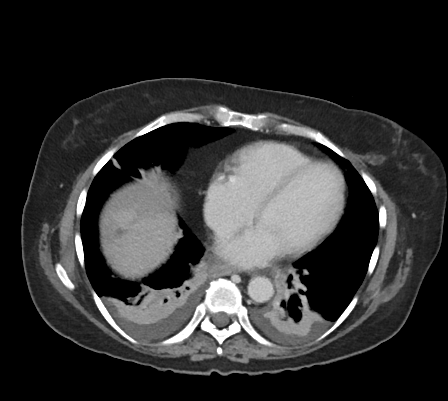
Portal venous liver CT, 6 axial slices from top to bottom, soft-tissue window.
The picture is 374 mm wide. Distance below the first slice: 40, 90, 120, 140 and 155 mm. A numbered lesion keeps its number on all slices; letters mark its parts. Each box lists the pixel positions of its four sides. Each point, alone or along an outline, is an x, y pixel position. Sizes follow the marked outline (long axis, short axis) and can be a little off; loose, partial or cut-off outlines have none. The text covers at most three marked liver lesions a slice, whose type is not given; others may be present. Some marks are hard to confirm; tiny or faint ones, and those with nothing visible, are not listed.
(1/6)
(1) This slice shows a hypoattenuating lesion in the right liver lobe, about 7 mm. It is too small to characterize. It lies within left=116, top=229, right=123, bottom=235.
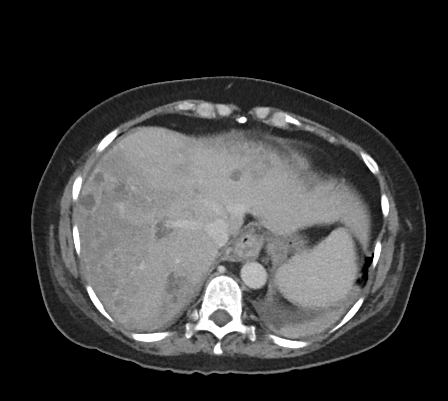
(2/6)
There are at least six marked areas on this slice; they are parts of at least four liver lesions. (2a) Large part with heterogeneous contrast enhancement, mainly in the right lobe, at (109, 184). (2b) Mildly hypoattenuating part, in the right hepatic lobe, posteriorly, at (108, 283). (3) Hypoattenuating mass lesion in the left hepatic lobe, at (262, 161). It is larger on the slices below. Part 2a enhances only in part, measuring from about 20 to 75 HU. Its outline is notched, as when neighboring lesions touch.
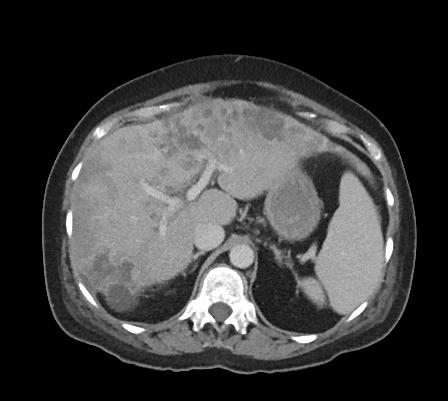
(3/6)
This slice shows at least four marked areas, which belong to at least three liver lesions. (3) Large hypoattenuating lesion, mostly in the left hepatic lobe, at (179, 135). (2a) Large lobulated hypoattenuating part, in the right hepatic lobe, subcapsular, at (114, 276). (2b) Hypoattenuating part, in the right hepatic lobe, at (92, 168). Lesion 3 measures about 55 HU against about 80 HU in the liver around it. It is partially enhancing, ranging from about 20 to 80 HU.
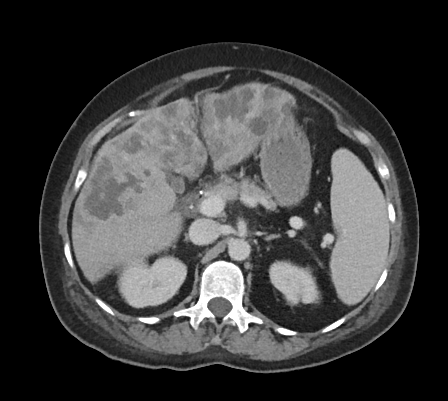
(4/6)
There are seven marked areas on this slice; they are parts of four liver lesions. (3a) Large lobulated hypoattenuating part, in the left liver lobe, abutting the liver capsule, at (268, 111). (3b) Lobulated hypoattenuating part, 59 x 50 mm overall, mainly in the left lobe, within left=141, top=101, right=204, bottom=167. (4) Hypoattenuating mass, in the right liver lobe, at (107, 194). Part 3a is hypoattenuating to the liver parenchyma by about 50 HU (40 versus 90 HU). It is partially enhancing, ranging from about 15 to 80 HU.
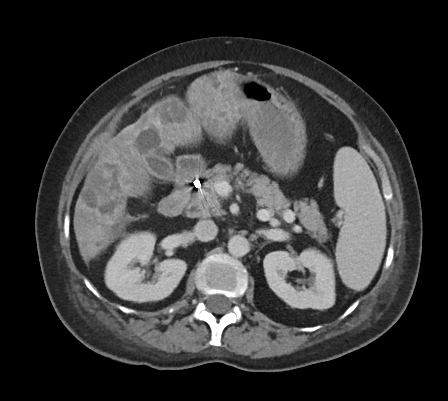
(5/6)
This slice shows at least four marked areas, which belong to at least two liver lesions. (4) Large hypoattenuating mass in the right hepatic lobe, abutting the liver capsule, at (104, 193). (3a) Hypoattenuating part, in the liver, at (148, 141). This slice passes near its lower end. (3b) Hypoattenuating part, mostly in the left hepatic lobe, at (172, 111). It is larger on the slices above. Lesion 4's attenuation is about 45 HU; the adjacent liver is about 65 HU. It enhances only in part, measuring from about 15 to 70 HU.
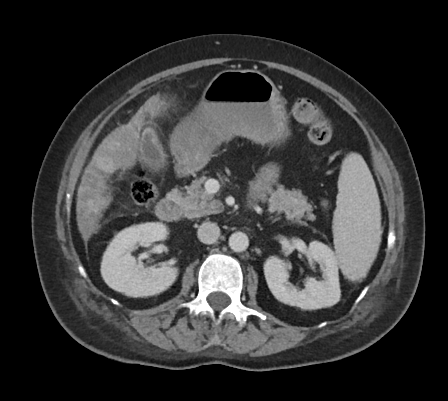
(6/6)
(4) Faintly hypoattenuating lesion in the right liver lobe. This slice passes near its lower end. It is hypoattenuating to the liver parenchyma by about 10 HU (50 versus 60 HU). Location on the image: (95, 190).
Conclusion: More than 15 liver lesions are marked in the scan in both lobes.